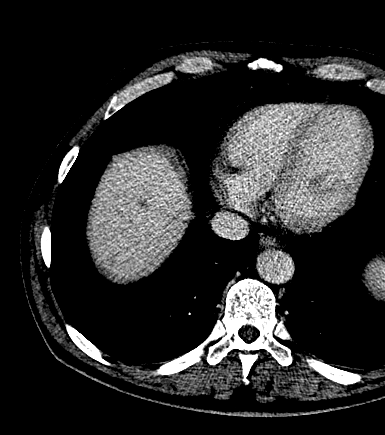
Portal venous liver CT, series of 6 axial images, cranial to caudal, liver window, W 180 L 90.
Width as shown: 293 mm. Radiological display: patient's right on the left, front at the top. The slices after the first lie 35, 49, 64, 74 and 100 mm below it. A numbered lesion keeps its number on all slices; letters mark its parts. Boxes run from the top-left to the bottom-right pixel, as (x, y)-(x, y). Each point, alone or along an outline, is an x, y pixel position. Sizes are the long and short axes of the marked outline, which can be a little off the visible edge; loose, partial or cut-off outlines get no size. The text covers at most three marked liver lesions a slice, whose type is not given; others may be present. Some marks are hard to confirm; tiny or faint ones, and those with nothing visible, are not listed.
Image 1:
(1) This slice shows a hypoattenuating lesion in the right lobe, about 7 by 5 mm. It is too small to characterize. Position: (140, 201)-(148, 207).
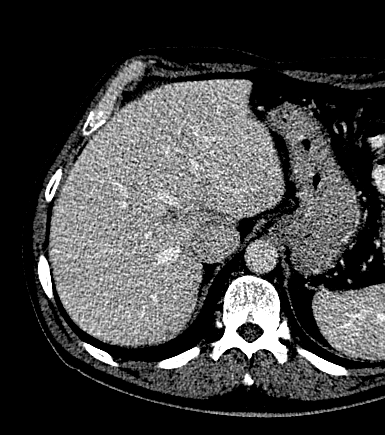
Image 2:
(2) There is a round hypoattenuating lesion in the liver, measuring about 11 by 10 mm. Its attenuation is about 75 HU; the adjacent liver is about 105 HU. It lies within (163, 208)-(177, 221).
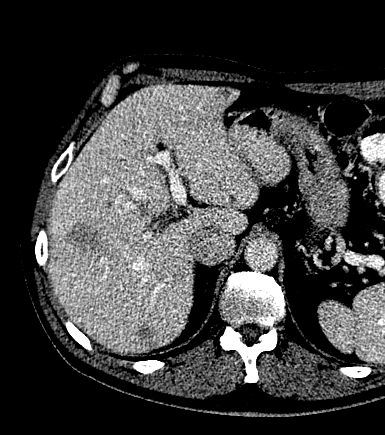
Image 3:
This slice shows at least three marked liver lesions. (3) Ovoid hypoattenuating lesion, 25 by 17 mm, in the right hepatic lobe, within (68, 224)-(98, 250). (4) Hypoattenuating lesion, 13 by 12 mm, in the right lobe, posteriorly, within (137, 325)-(153, 339). (5) Hypoattenuating focal lesion, 6 mm, in the left liver lobe, within (229, 195)-(235, 202). At this size, lesion 5 is too small to characterize. Lesion 3 measures about 80 HU against about 110 HU in the liver around it.
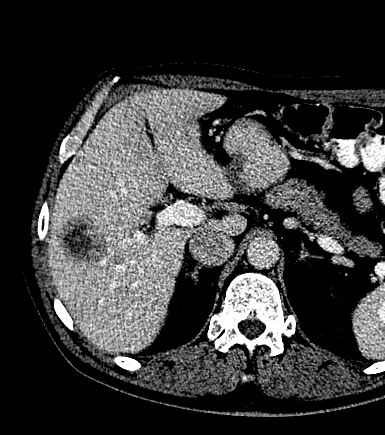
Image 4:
(3) There is a hypoattenuating lesion in the right hepatic lobe, measuring about 39 by 32 mm. It is hypoattenuating to the liver parenchyma by about 50 HU (60 versus 110 HU). It enhances only in part, measuring from about 20 to 95 HU. Its bounding box is (59, 215)-(105, 262).
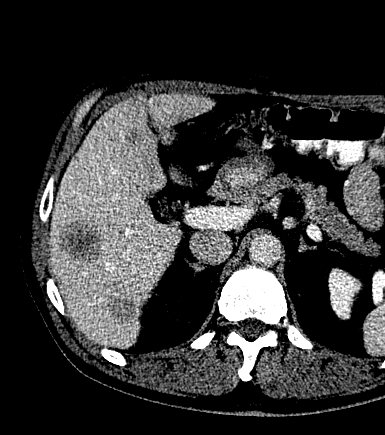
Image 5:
Three marked liver lesions are seen on this slice. (3) 34 by 28 mm rounded hypoattenuating mass lesion in the right liver lobe, within (59, 222)-(100, 260). (6) 22 by 17 mm hypoattenuating focal lesion in the right liver lobe, toward the back, within (108, 297)-(135, 321). (7) Hypoattenuating focal lesion, in the right liver lobe, toward the front, at (133, 137). This slice passes near its upper end. Lesion 3 measures about 70 HU against about 110 HU in the liver around it.
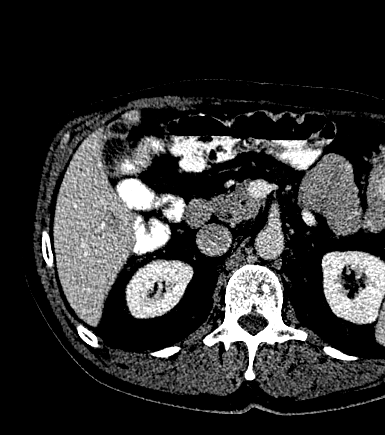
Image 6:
(8) Hypoattenuating focal lesion in the right hepatic lobe, about 11 by 9 mm. It is hypoattenuating to the liver parenchyma by about 25 HU (85 versus 110 HU). It lies within (107, 215)-(118, 228).
IMPRESSION: Eight marked liver lesions are seen on these slices in both lobes. The largest is 3.8 x 3.8 x 3.7 cm in extent (transverse x anteroposterior x craniocaudal), about 25 mL.